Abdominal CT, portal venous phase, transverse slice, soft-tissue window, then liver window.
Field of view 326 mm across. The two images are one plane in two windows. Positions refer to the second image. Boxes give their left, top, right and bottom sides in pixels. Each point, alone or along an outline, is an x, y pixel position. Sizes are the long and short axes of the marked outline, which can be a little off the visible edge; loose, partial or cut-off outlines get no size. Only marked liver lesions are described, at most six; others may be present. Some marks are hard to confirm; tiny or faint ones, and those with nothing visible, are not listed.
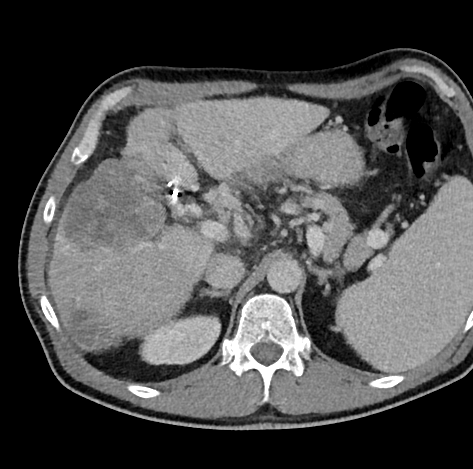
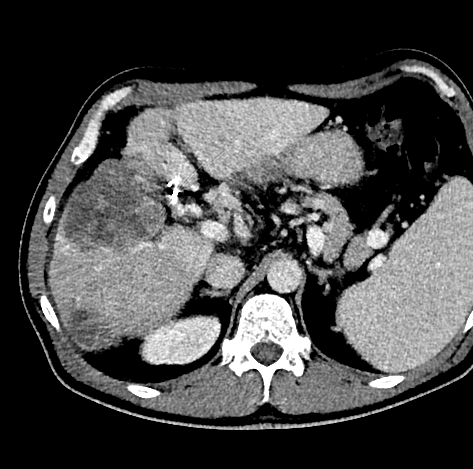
This slice shows two marked liver lesions. (1) 7.6 x 6.1 cm hypoattenuating, poorly enhancing lesion in the right lobe, abutting the liver capsule, outline (133, 157) (136, 157) (155, 173) (155, 187) (158, 194) (157, 202) (161, 211) (161, 218) (155, 229) (153, 237) (141, 240) (122, 249) (98, 244) (89, 250) (81, 250) (66, 237) (62, 227) (68, 202) (75, 189) (86, 182) (105, 162) (120, 161). (2) 3.2 x 2.5 cm oval hypoattenuating, poorly enhancing lesion in the right liver lobe, outline (77, 308) (90, 308) (96, 311) (105, 322) (110, 332) (109, 337) (103, 342) (94, 345) (86, 345) (79, 342) (71, 334) (67, 324) (69, 313) (71, 310). Lesion 1 measures about 45 HU against about 85 HU in the liver around it.